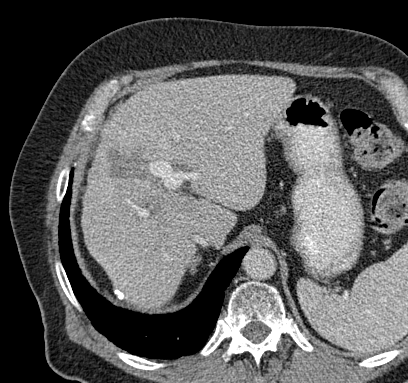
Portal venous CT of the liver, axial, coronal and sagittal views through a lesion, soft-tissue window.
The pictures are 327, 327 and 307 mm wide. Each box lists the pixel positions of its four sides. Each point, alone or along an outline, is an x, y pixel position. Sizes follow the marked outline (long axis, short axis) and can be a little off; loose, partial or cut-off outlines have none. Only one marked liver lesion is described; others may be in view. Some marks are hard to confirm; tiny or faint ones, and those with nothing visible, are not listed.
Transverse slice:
Rounded hypoattenuating, poorly enhancing lesion mostly in the right hepatic lobe, about 37 x 32 mm. It is hypoattenuating to the liver parenchyma by about 40 HU (55 versus 95 HU). Outline: (138, 145) (143, 146) (145, 149) (145, 157) (147, 161) (145, 165) (146, 172) (145, 176) (142, 178) (138, 177) (120, 178) (110, 175) (107, 168) (108, 166) (106, 157) (107, 151) (110, 148) (131, 149).
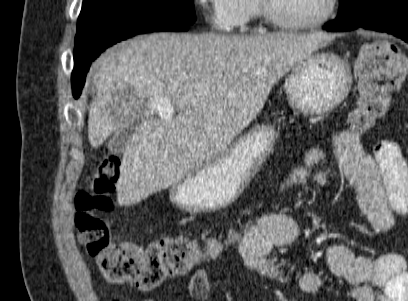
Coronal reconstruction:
37 x 30 mm. Outline: (123, 85) (134, 85) (144, 93) (147, 101) (145, 107) (142, 110) (141, 116) (137, 120) (134, 120) (129, 124) (125, 124) (124, 126) (117, 126) (116, 124) (112, 124) (105, 118) (103, 110) (107, 100) (110, 97) (110, 93) (115, 89) (122, 87).
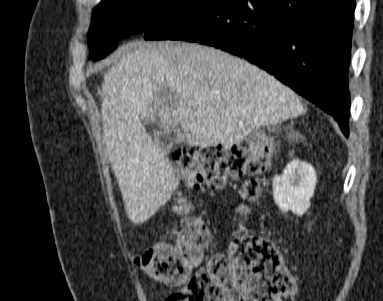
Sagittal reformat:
35 x 26 mm. Its outline runs through (157, 85) (165, 85) (166, 87) (172, 87) (176, 91) (178, 96) (178, 103) (174, 110) (175, 120) (173, 124) (171, 124) (170, 126) (163, 126) (162, 124) (150, 122) (147, 118) (148, 102) (152, 95) (153, 89).
Conclusion: The lesion spans 37 mm transverse, 30 mm anteroposterior and 34 mm craniocaudal, volume about 17 mL.